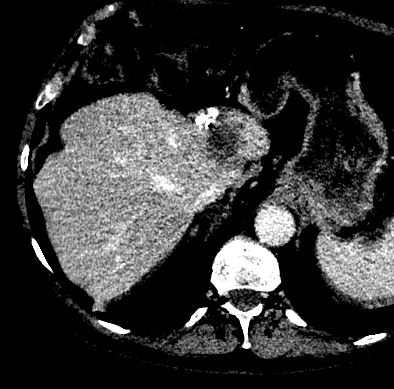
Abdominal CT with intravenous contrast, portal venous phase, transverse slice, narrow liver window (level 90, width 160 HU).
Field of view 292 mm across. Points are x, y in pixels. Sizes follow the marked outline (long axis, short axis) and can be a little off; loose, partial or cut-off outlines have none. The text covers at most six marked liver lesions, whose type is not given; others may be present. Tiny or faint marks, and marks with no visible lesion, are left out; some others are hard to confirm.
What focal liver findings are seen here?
This slice shows a rounded hypoattenuating mass mostly in the left hepatic lobe, about 3.5 x 3.2 cm.
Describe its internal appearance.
It measures about 50 HU against about 105 HU in the liver around it. It enhances only in part, measuring from about 20 to 95 HU.